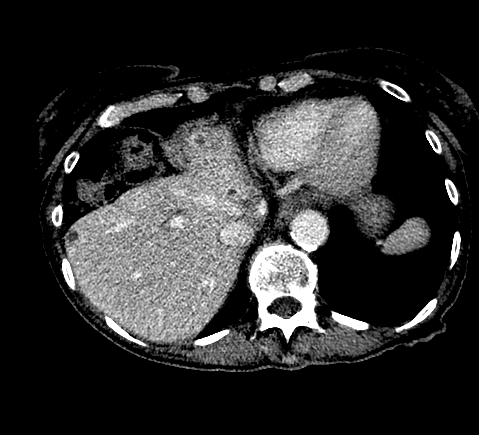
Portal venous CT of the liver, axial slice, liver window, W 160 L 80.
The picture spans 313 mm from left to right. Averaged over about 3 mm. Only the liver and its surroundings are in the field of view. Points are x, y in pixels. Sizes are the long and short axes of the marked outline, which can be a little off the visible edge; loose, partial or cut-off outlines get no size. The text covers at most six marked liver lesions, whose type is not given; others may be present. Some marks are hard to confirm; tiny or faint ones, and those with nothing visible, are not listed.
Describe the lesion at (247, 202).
Hypoattenuating lesion in the liver. It measures about 65 HU against about 95 HU in the liver around it.
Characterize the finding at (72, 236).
Hypoattenuating lesion in the right hepatic lobe, about 8 by 6 mm. It is too small to characterize.